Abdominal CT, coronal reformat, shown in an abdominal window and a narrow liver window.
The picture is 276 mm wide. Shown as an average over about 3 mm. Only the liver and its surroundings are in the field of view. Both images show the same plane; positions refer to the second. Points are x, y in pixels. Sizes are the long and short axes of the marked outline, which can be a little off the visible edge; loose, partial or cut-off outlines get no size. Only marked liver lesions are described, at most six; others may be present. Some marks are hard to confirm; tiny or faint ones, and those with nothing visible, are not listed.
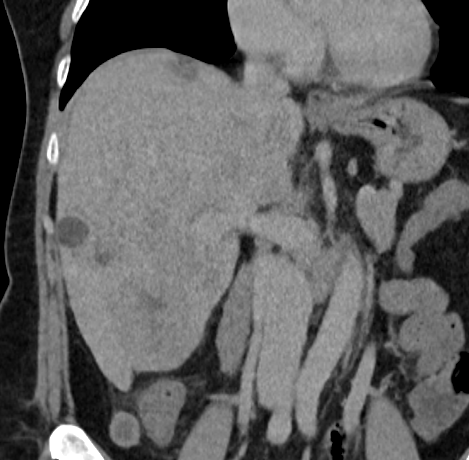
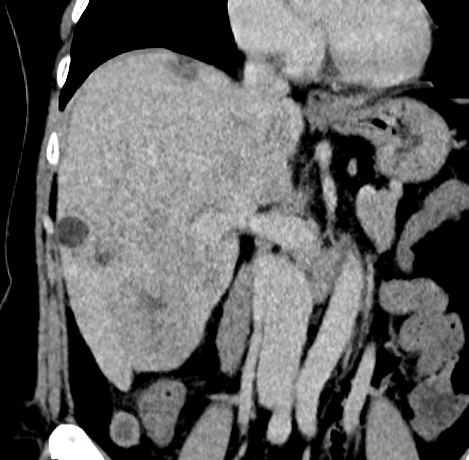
This plane shows at least four marked areas, which belong to at least two liver lesions. (1a) Large slightly hypoattenuating part, in the right hepatic lobe, at (152, 310). (1b) Mildly hypoattenuating part in the right liver lobe, at (110, 249). (1c) 2.2 x 2.0 cm rounded hypoattenuating part in the right lobe, at (71, 232). (2) 1.8 x 1.5 cm hypoattenuating lesion in the right liver lobe, abutting the liver capsule, at (184, 69). Part 1a's attenuation is about 65 HU; the adjacent liver is about 75 HU. Its outline is notched, as when neighboring lesions touch.